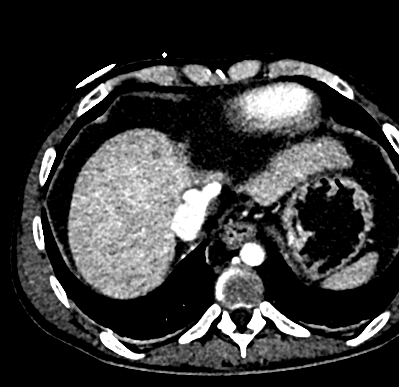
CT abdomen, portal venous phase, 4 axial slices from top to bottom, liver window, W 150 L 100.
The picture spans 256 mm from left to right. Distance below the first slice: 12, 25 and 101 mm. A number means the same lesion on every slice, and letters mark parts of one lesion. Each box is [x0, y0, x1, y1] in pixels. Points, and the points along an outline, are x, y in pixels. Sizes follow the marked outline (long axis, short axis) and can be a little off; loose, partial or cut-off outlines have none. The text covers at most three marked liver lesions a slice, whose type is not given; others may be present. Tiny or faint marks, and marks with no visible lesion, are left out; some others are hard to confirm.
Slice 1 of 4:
(1) Hypoattenuating lesion in the liver, about 0.8 cm. It is too small to characterize. Position: [151, 148, 162, 158].
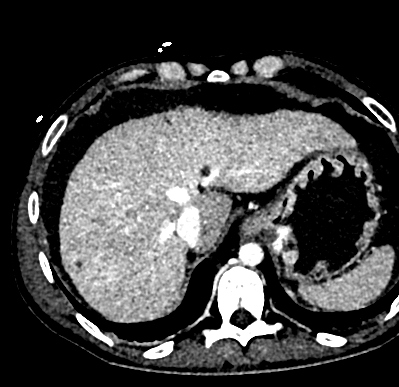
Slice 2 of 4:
At least two marked liver lesions are seen on this slice. (2) Hypoattenuating lesion, 0.7 cm, in the liver, within [200, 166, 209, 175]. (3) Hypoattenuating lesion, 0.6 cm, in the right lobe, toward the back, within [75, 261, 82, 268]. Both are too small to characterize.
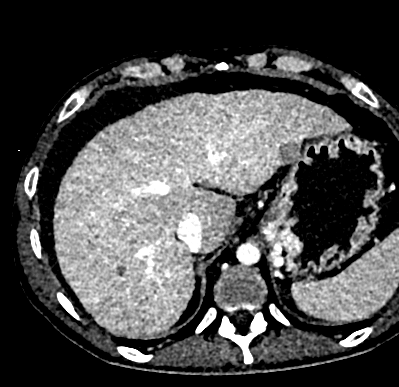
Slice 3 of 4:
Two focal liver lesions are marked on this slice. (4) Rounded hypoattenuating lesion, 1.4 x 1.2 cm, in the left hepatic lobe, within [279, 142, 297, 161]. (5) Hypoattenuating lesion, 0.6 cm, in the right liver lobe, posteriorly, within [117, 266, 124, 274]. At this size, lesion 5 is too small to characterize. Lesion 4 measures about 100 HU against about 130 HU in the liver around it.
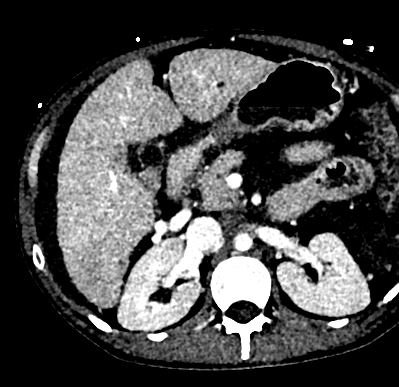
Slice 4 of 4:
(6) This slice shows a hypoattenuating lesion in the left liver lobe, about 0.4 cm. It is too small to characterize. It lies within [217, 82, 223, 87].
Summary: Six marked liver lesions are seen on these slices in both lobes. The largest spans 12 mm transverse, 13 mm anteroposterior and 12 mm craniocaudal, volume about 1 mL.